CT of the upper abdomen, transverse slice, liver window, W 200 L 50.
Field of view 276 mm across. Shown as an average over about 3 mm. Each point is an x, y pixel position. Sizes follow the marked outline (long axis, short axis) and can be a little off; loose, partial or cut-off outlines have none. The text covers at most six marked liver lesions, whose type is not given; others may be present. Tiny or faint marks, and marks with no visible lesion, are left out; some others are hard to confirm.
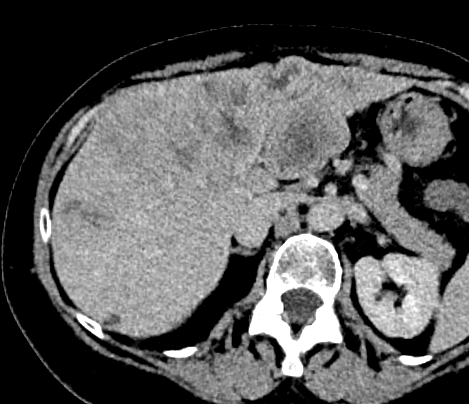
Description: This slice shows at least six marked areas, which belong to at least five liver lesions. (1a) Large lobulated hypoattenuating part, in the liver, at (215, 114). (2) 49 by 38 mm hypoattenuating mass mainly in the left lobe, at (306, 135). (3) Faintly hypoattenuating mass, in the right liver lobe, at (93, 215). (1b) Hypoattenuating part, in the left liver lobe, subcapsular, at (275, 79). (4) Hypoattenuating lesion in the left hepatic lobe, at (348, 82). (5) Hypoattenuating lesion, 9 by 7 mm, in the right lobe, posteriorly, at (113, 320). Part 1a is hypoattenuating to the liver parenchyma by about 20 HU (55 versus 75 HU). Its outline is notched, as when neighboring lesions touch.
IMPRESSION: Multiple liver lesions in both lobes. All are hypoattenuating to the liver.